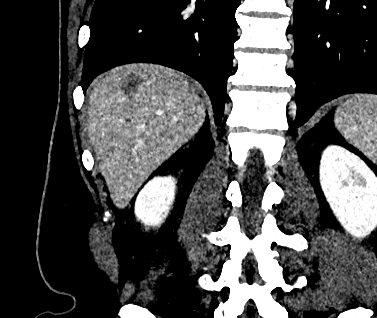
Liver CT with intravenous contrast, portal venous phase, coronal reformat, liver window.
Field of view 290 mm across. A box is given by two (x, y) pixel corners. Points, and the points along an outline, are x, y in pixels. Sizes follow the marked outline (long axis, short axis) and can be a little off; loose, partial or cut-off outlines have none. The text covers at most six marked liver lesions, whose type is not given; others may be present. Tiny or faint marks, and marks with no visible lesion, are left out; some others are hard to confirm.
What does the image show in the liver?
Round hypoattenuating lesion in the right lobe, about 1.8 x 1.6 cm.
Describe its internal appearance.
It is hypoattenuating to the liver parenchyma by about 45 HU (65 versus 110 HU).
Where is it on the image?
Its bounding box is (121, 73)-(142, 95).